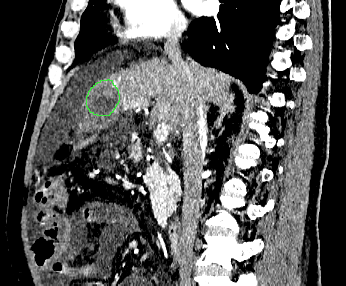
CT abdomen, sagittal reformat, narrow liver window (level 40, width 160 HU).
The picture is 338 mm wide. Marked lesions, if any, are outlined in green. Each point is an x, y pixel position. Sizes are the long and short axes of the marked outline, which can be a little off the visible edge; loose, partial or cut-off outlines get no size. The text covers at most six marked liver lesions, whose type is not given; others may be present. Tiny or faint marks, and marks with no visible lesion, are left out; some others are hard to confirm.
This plane shows a nearly isoattenuating mass in the left liver lobe, about 3.6 x 2.9 cm. It measures about 30 HU against about 35 HU in the liver around it.